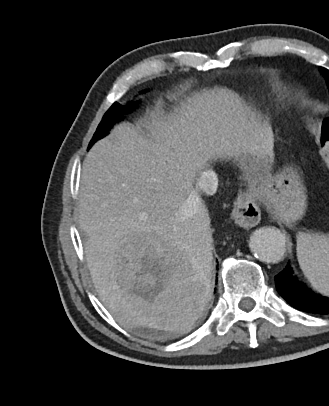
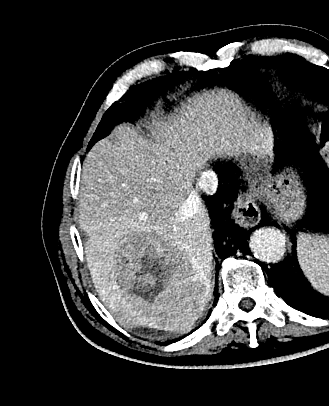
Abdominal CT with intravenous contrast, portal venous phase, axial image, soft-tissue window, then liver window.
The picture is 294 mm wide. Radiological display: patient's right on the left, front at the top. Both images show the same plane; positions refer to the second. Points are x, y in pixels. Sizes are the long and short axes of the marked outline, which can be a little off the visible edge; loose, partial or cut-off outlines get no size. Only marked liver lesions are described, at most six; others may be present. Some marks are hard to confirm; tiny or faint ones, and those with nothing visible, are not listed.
Two marked liver lesions are seen on this slice. (1) 93 by 65 mm ovoid mildly hypoattenuating mass in the right lobe, at (156, 273). (2) Hypoattenuating lesion, in the right liver lobe, at (84, 236). It is larger on the slices below. Lesion 1's attenuation is about 75 HU; the adjacent liver is about 90 HU.